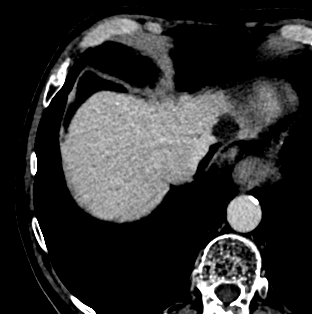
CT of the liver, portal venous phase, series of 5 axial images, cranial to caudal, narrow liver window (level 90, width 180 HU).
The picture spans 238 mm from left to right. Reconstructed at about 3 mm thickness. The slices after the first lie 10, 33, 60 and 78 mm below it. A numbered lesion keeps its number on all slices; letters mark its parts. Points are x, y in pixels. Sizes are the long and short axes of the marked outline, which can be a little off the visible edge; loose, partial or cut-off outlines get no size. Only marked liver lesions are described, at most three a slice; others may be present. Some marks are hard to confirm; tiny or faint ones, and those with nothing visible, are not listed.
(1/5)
(1) There is a rounded hypoattenuating focal lesion in the left lobe, measuring about 2.2 x 2.2 cm. It is hypoattenuating to the liver parenchyma by about 95 HU (10 versus 105 HU).
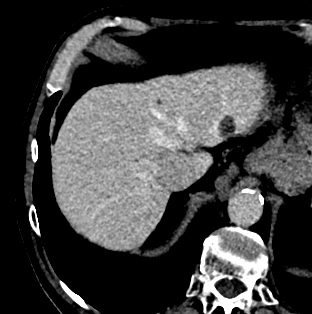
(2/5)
This slice shows two marked liver lesions. (1) 1.6 x 1.3 cm hypoattenuating, poorly enhancing focal lesion in the left lobe, at (227, 127). (2) 0.5 cm hypoattenuating lesion in the liver, at (159, 102). At this size, lesion 2 is too small to characterize. Lesion 1's attenuation is about 40 HU; the adjacent liver is about 115 HU.
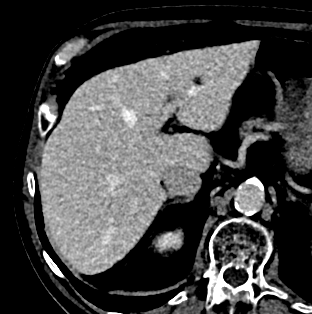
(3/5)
(3) Hypoattenuating focal lesion in the left hepatic lobe, about 0.8 cm. At this size it is too small to characterize. Location on the image: (197, 80).
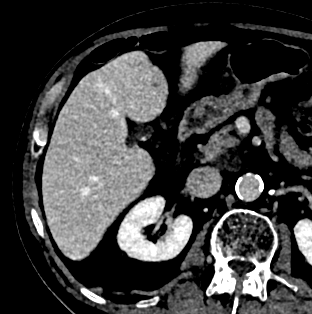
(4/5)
(4) Hypoattenuating lesion in the liver, about 0.5 cm. At this size it is too small to characterize. It lies at (154, 84).
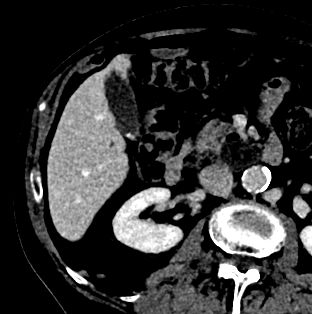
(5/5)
(5) A hypoattenuating lesion is seen in the right liver lobe; it measures about 0.6 cm on this slice. It is too small to characterize. It lies at (112, 143).
Summary: These slices show five marked liver lesions in both lobes.